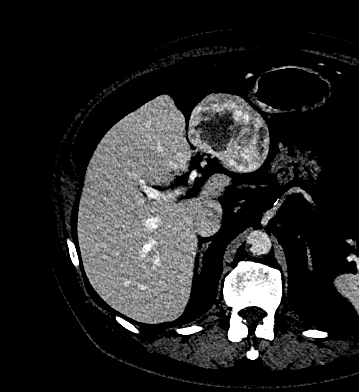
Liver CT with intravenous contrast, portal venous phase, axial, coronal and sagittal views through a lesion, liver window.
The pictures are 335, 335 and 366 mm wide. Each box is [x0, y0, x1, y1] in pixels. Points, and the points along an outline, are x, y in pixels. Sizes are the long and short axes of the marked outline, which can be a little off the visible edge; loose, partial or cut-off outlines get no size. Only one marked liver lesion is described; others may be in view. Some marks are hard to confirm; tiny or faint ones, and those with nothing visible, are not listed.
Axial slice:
This slice shows a large hypoattenuating lesion mostly in the left hepatic lobe, subcapsular. It measures about 85 HU against about 120 HU in the liver around it. It enhances unevenly, from about 45 to 140 HU. It lies at (220, 130).
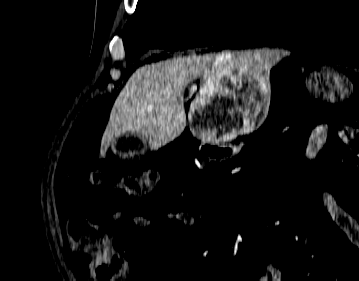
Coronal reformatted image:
It lies at (239, 99).
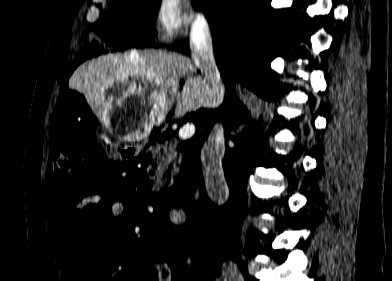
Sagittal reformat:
Position: (130, 94).
Summary: Large hypoattenuating lesion mostly in the left hepatic lobe.